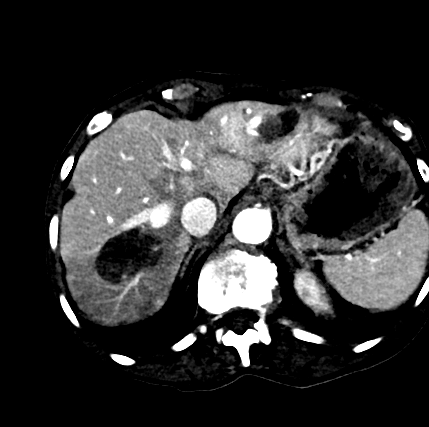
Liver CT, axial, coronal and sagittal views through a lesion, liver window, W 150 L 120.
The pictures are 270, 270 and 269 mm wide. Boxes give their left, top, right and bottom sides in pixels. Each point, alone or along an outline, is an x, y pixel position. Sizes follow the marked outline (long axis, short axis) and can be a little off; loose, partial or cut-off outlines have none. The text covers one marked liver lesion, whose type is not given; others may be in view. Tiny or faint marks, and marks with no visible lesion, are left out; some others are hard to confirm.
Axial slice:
A hypoattenuating mass lesion is seen in the right hepatic lobe; it measures about 44 by 28 mm on this slice. Its attenuation is about 50 HU; the adjacent liver is about 110 HU. Its margin is well defined. Location on the image: left=95, top=228, right=161, bottom=283.
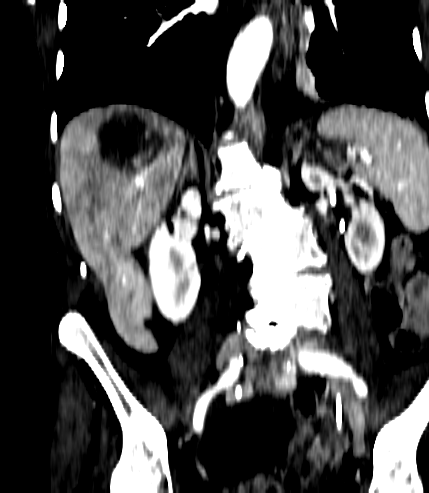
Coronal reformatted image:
42 by 38 mm. It lies within left=97, top=111, right=161, bottom=170.
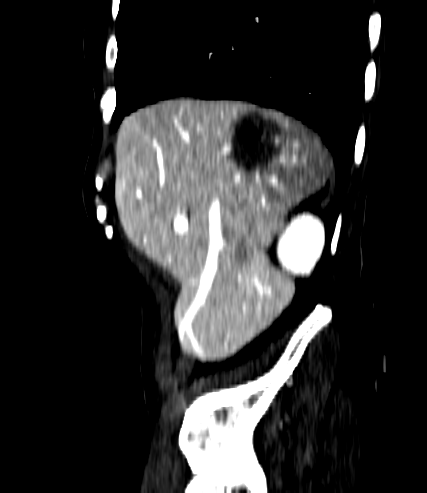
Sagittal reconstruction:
39 by 33 mm. Position: left=231, top=111, right=281, bottom=170.
IMPRESSION: The lesion is 4.2 x 3.5 x 3.8 cm in extent (transverse x anteroposterior x craniocaudal), about 25 mL.